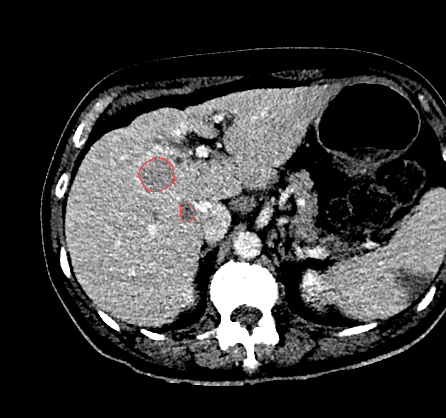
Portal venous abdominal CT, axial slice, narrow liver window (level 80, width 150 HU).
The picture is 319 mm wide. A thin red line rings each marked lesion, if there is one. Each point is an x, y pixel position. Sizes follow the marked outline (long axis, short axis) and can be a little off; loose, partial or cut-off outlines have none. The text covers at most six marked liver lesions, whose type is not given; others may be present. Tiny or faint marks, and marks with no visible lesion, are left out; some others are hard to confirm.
- Findings: Two marked liver lesions are seen on this slice. (1) Round mildly hypoattenuating focal lesion, 25 x 24 mm, in the liver, at (157, 174). (2) 13 x 10 mm hypoattenuating lesion in the liver, at (187, 211).
- Appearance: Lesion 1 is hypoattenuating to the liver parenchyma by about 15 HU (90 versus 105 HU).
- Impression: Multiple liver lesions, up to 2.5 cm here.